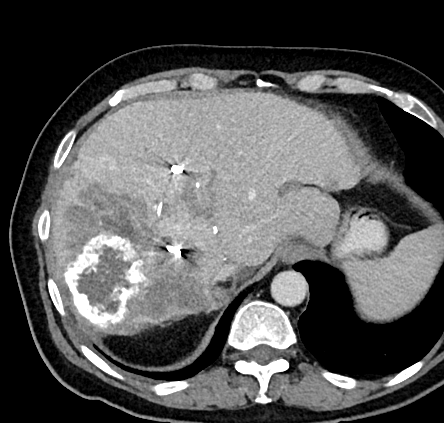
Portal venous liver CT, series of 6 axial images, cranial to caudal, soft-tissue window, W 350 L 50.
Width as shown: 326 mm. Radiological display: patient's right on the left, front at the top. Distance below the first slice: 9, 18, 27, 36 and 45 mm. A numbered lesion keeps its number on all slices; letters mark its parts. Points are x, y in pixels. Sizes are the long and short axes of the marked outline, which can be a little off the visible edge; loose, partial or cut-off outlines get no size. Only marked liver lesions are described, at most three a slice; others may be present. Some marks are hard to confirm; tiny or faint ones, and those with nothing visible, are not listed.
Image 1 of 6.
This slice shows at least three marked liver lesions. (1) Large heterogeneous mass lesion mostly in the right hepatic lobe, subcapsular, at (136, 278). (2) Hypoattenuating lesion in the liver, at (189, 197). It is larger on the slices above. (3) Hypoattenuating lesion, in the right liver lobe, at (69, 174). This slice passes near its upper end. A markedly hyperattenuating focus of over 1000 HU lies within lesion 1.
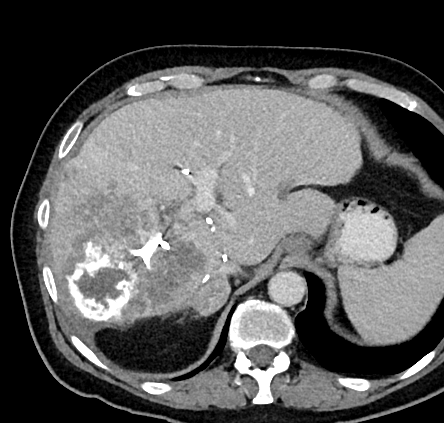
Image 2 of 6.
This slice shows at least two marked liver lesions. (1) Large heterogeneous mass, mainly in the right lobe, subcapsular, at (125, 268). (3) Hypoattenuating focal lesion, in the right hepatic lobe, at (70, 173). Lesion 1 contains markedly hyperattenuating material (over 1000 HU).
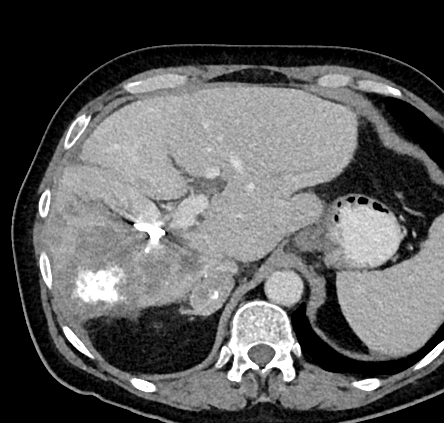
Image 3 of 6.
(1) This slice shows a large lesion mainly in the right lobe, subcapsular. Position: (122, 275).
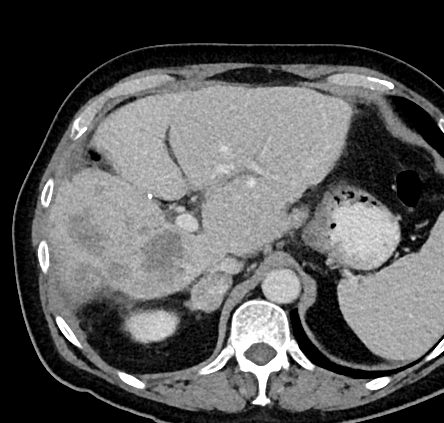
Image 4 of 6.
(1) Large hypoattenuating lesion in the right lobe, subcapsular. Position: (116, 284).
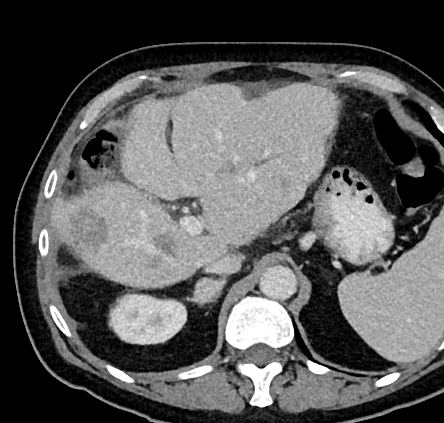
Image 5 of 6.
This slice shows at least three marked areas, which belong to at least two liver lesions. (1a) Hypoattenuating part, 33 x 29 mm, in the right liver lobe, at (88, 230). (1b) Hypoattenuating part, 28 x 18 mm overall, in the right liver lobe, at (166, 245). (4) 8 mm hypoattenuating lesion in the left liver lobe, at (284, 183). Lesion 4 is too small to characterize. Part 1a's attenuation is about 70 HU; the adjacent liver is about 105 HU.
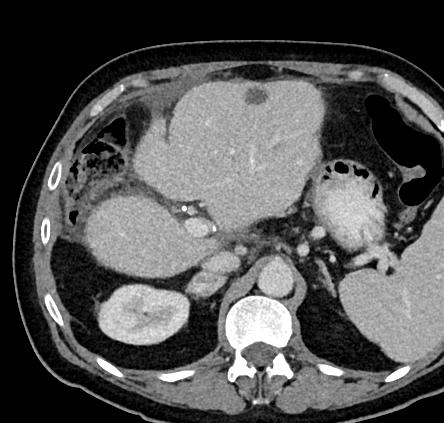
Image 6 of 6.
(5) This slice shows a round hypoattenuating focal lesion in the left lobe, about 17 x 15 mm. It measures about 20 HU against about 105 HU in the liver around it. It is well defined.
Impression: Five marked liver lesions are seen on these slices in both lobes.